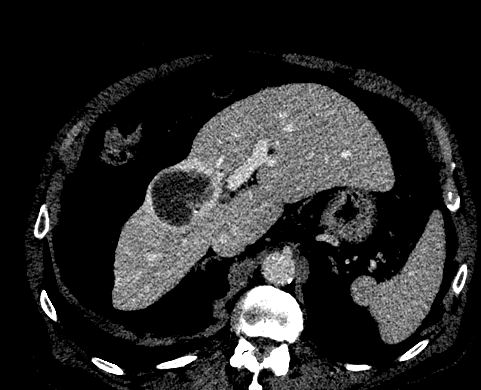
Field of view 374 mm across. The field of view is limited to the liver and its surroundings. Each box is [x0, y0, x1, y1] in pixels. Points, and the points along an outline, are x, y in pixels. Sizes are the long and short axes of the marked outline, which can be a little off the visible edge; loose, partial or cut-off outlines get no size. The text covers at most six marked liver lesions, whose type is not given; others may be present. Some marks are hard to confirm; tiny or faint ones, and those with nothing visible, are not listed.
Liver CT, portal venous phase, transverse slice, liver window, W 200 L 120.
Findings: There is a rounded hypoattenuating, poorly enhancing lesion in the liver, measuring about 4.9 x 4.3 cm. Its attenuation is about 50 HU; the adjacent liver is about 135 HU. It is well circumscribed. Outline: 175,170 184,172 195,172 203,175 209,180 209,184 212,190 210,196 207,199 197,204 192,209 189,221 181,225 173,225 160,218 155,212 151,196 151,188 155,180 163,173.
Impression: Rounded hypoattenuating, poorly enhancing lesion in the liver, up to 4.9 cm here.